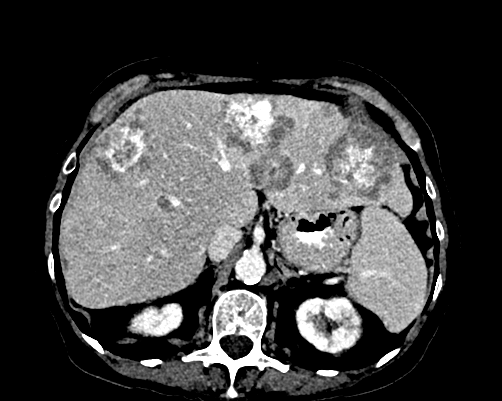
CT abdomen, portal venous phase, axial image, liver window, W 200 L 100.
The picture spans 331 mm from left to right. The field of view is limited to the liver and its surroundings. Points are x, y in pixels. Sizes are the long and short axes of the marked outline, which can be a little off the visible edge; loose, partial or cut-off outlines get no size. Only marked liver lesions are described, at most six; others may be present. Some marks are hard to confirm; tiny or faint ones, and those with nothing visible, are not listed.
Description: This slice shows five marked areas, which belong to four liver lesions. (1) Lobulated mass with heterogeneous contrast enhancement, 69 by 42 mm overall, in the left liver lobe, at (255, 125). (2a) Part with heterogeneous enhancement, 56 by 47 mm, in the left hepatic lobe, at (359, 163). (3) Lesion with heterogeneous enhancement, 43 by 35 mm, in the liver, at (122, 152). (4) Hypoattenuating lesion, 8 mm, in the liver, at (164, 203). (2b) Hypoattenuating part in the left liver lobe, at (328, 111). Lesion 1's outline is notched, as when neighboring lesions touch.
IMPRESSION: Multiple liver lesions, up to 6.9 cm here.